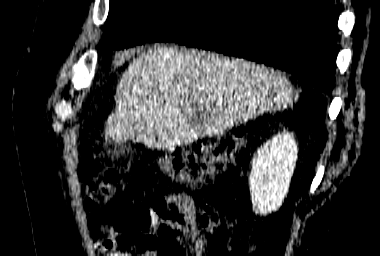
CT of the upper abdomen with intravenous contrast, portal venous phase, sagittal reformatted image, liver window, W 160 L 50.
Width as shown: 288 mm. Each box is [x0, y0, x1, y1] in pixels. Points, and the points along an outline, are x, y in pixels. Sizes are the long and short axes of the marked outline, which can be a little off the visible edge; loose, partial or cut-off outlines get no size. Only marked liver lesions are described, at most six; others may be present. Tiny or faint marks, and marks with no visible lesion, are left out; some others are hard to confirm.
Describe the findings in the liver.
There is a hypoattenuating lesion in the right hepatic lobe.
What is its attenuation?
It measures about 50 HU against about 75 HU in the liver around it.
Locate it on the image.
Position: (197, 115).